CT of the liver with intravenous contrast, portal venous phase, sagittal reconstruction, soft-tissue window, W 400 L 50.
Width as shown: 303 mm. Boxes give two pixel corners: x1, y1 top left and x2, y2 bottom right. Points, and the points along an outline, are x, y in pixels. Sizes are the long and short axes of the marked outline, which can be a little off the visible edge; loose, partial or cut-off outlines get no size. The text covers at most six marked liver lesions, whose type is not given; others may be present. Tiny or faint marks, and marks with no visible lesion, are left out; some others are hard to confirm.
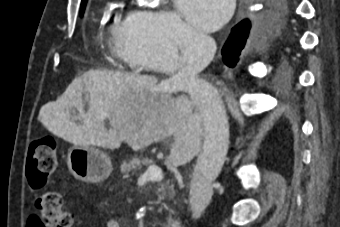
Description: A round hypoattenuating mass lesion is seen in the liver; it measures about 63 by 54 mm on this plane. Its attenuation is about 80 HU; the adjacent liver is about 100 HU. Its edge follows 129,86 140,87 141,89 147,89 152,91 159,91 166,93 172,103 175,113 176,130 162,139 150,141 147,144 138,147 129,144 127,141 117,136 111,126 108,118 108,113 111,103.
Impression: Round hypoattenuating mass lesion in the liver, up to 6.3 cm here.